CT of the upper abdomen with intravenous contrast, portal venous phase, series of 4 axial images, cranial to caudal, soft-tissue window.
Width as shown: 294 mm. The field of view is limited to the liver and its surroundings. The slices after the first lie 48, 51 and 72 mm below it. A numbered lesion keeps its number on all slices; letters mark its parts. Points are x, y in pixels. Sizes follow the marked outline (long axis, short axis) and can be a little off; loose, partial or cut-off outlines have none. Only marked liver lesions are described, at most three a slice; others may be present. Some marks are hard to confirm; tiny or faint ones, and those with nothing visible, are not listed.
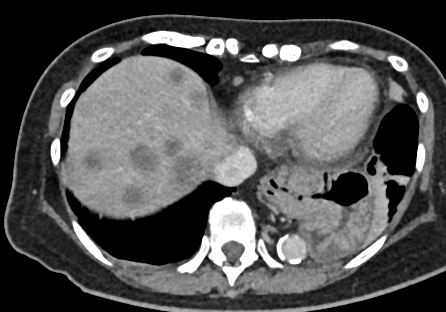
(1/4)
At least seven marked liver lesions are seen on this slice. (1) 36 by 26 mm poorly enhancing, hypoattenuating mass lesion in the liver, at (186, 170). (2) Hypoattenuating lesion, in the right hepatic lobe, at (131, 196). It is larger on the slices below. (3) Poorly enhancing, hypoattenuating lesion, 23 by 19 mm, in the right hepatic lobe, at (142, 158). Lesion 1 is hypoattenuating to the liver parenchyma by about 50 HU (45 versus 95 HU).
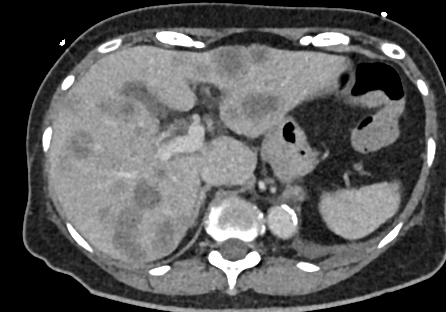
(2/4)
There are ten marked areas on this slice; they are parts of eight liver lesions. (2a) Lobulated hypoattenuating part, in the right lobe, posteriorly, at (124, 219). (4) Hypoattenuating lesion in the right lobe, at (81, 146). (5) 37 by 23 mm ovoid hypoattenuating lesion in the left hepatic lobe, at (233, 63). Part 2a measures about 60 HU against about 100 HU in the liver around it. It enhances only in part, measuring from about 30 to 100 HU.
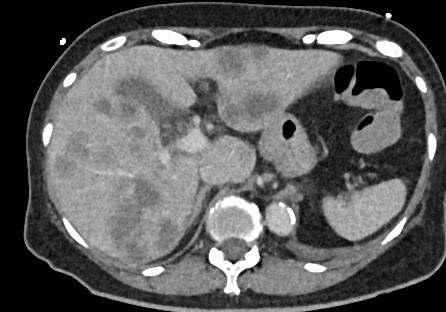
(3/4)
Five marked liver lesions are seen on this slice. (2) Lobulated hypoattenuating lesion, in the right hepatic lobe, posteriorly, abutting the liver capsule, at (126, 221). (4) Hypoattenuating lesion in the right hepatic lobe, at (79, 147). (6) 40 by 21 mm oval hypoattenuating, poorly enhancing lesion in the liver, at (254, 106). Lesion 2 is hypoattenuating to the liver parenchyma by about 45 HU (55 versus 100 HU). It is partially enhancing, ranging from about 30 to 95 HU.
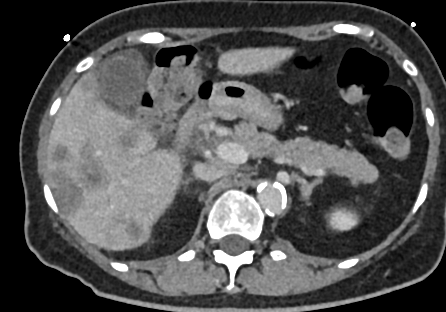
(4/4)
This slice shows at least three marked liver lesions. (4) Hypoattenuating mass in the right hepatic lobe, at (88, 172). (2) Hypoattenuating lesion in the right lobe, toward the back, at (134, 227). This slice passes near its lower end. (7) Rounded hypoattenuating, poorly enhancing lesion, in the right liver lobe, at (127, 138). It is larger on the slices above. Lesion 4 is hypoattenuating to the liver parenchyma by about 45 HU (55 versus 100 HU). It is partially enhancing, ranging from about 30 to 85 HU.
Conclusion: More than 15 liver lesions are marked in the scan in both lobes.